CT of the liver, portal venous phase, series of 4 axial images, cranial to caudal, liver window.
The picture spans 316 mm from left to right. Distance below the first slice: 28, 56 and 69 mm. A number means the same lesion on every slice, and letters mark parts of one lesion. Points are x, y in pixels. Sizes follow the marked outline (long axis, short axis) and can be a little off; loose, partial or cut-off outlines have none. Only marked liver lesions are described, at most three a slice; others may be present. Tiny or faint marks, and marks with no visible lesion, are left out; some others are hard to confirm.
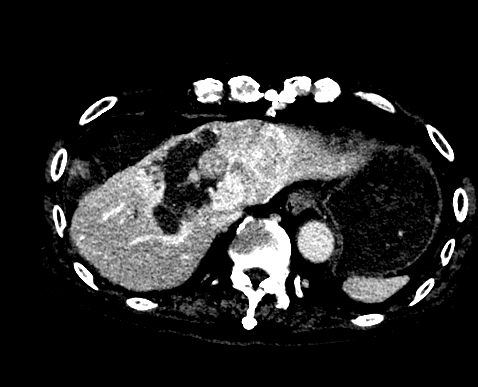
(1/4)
(1) This slice shows a large heterogeneously enhancing mass lesion in the liver. It is partially enhancing, ranging from about 25 to 175 HU. It could be a cluster of lesions or two adjacent lesions that have merged. It lies at (244, 163).
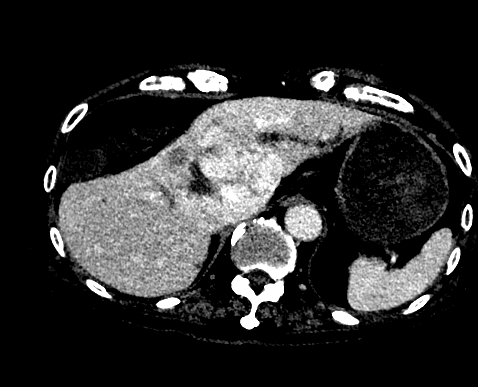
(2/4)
(1) Large heterogeneously enhancing lesion in the liver. It ranges from about 60 to 185 HU. Location on the image: (229, 171).
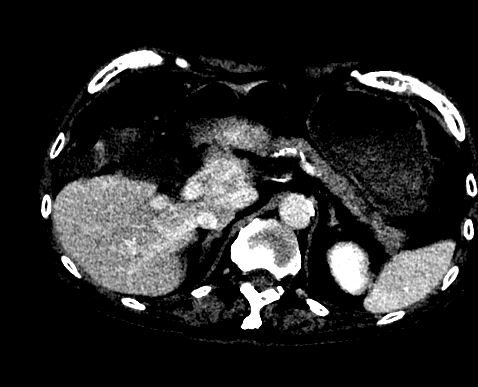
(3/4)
(1) Hyperattenuating mass lesion in the liver. This slice passes near its lower end. It measures about 145 HU against about 115 HU in the liver around it. Position: (230, 186).
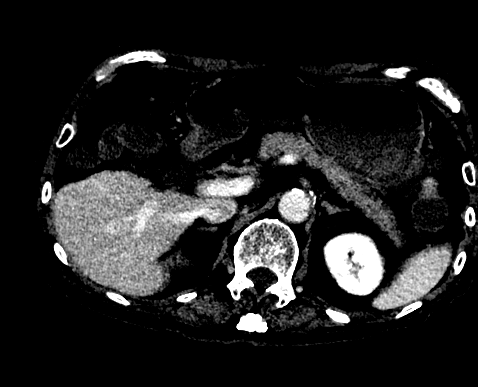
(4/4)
No liver lesion is outlined on this slice. The liver measures about 125 HU.
Impression: One liver lesion is marked in the scan.